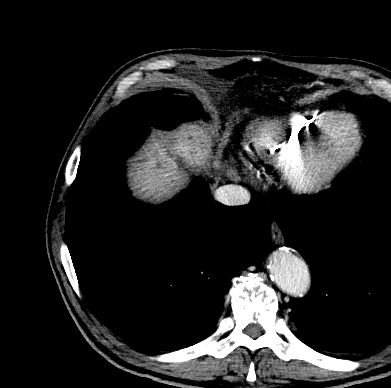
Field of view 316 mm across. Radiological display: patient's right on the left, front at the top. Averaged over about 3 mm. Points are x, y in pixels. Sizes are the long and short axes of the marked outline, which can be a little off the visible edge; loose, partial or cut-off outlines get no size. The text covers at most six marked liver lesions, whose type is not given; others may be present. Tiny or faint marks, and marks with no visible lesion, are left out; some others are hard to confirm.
CT of the upper abdomen with intravenous contrast, portal venous phase, axial image, liver window, W 180 L 60.
FINDINGS: This slice shows a hypoattenuating focal lesion in the liver. This slice passes near its upper end. Position: (159, 165).
Summary: Hypoattenuating focal lesion in the liver.